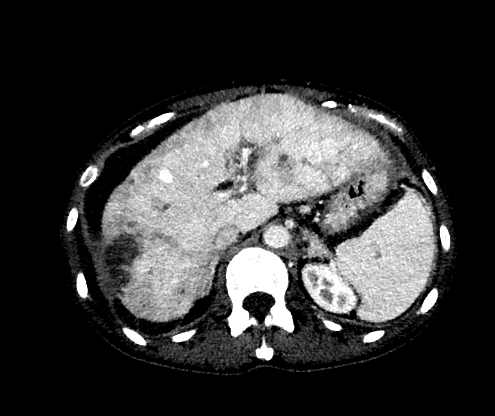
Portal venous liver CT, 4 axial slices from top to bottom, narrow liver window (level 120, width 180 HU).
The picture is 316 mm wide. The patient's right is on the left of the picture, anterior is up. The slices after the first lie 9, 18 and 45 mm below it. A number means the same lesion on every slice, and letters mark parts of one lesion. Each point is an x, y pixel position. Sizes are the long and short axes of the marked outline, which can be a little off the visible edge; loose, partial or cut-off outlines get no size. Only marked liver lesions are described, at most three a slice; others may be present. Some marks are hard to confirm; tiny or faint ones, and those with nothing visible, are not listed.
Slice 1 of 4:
Two marked liver lesions are seen on this slice. (1) Hypoattenuating mass in the right lobe, at (125, 248). (2) Hypoattenuating lesion in the liver, at (285, 166). Lesion 1's attenuation is about 60 HU; the adjacent liver is about 145 HU. It may consist of adjoining lesions.
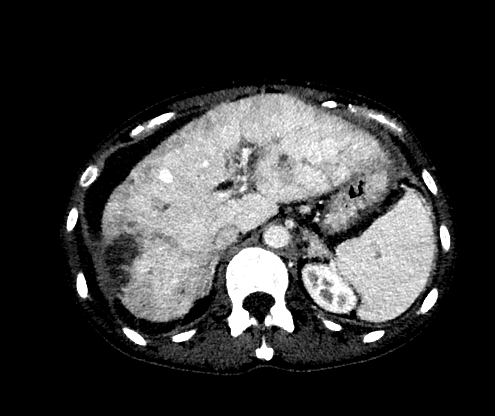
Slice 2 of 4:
Two marked liver lesions are seen on this slice. (1) Lobulated hypoattenuating lesion in the right liver lobe, at (118, 255). (2) 19 x 14 mm ovoid hypoattenuating focal lesion in the liver, at (284, 167). Lesion 1's attenuation is about 65 HU; the adjacent liver is about 150 HU. It shows heterogeneous contrast enhancement, from about 40 to 115 HU.
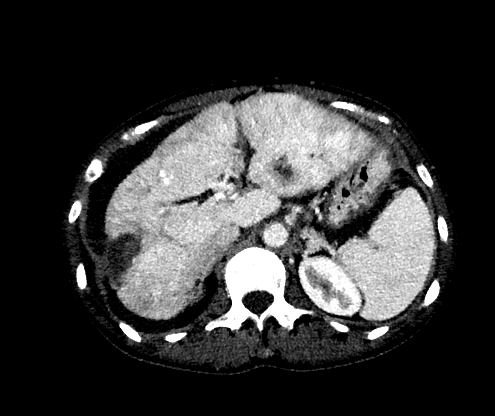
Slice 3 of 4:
At least two marked liver lesions are seen on this slice. (1) 39 x 22 mm hypoattenuating lesion in the right hepatic lobe, at (118, 256). (2) Oval hypoattenuating lesion, 19 x 15 mm, in the liver, at (282, 171). Lesion 1's attenuation is about 60 HU; the adjacent liver is about 155 HU.
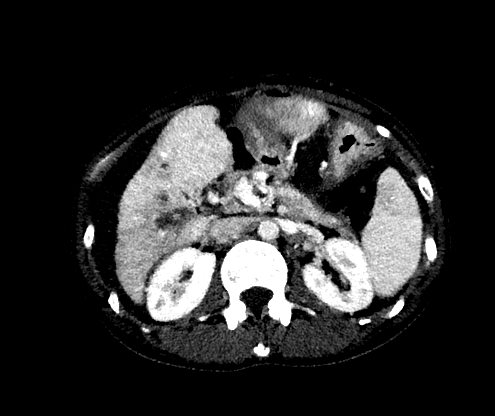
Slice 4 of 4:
(3) A hypoattenuating lesion is seen in the right lobe. Its attenuation is about 95 HU; the adjacent liver is about 155 HU. It enhances unevenly, from about 60 to 140 HU. It lies at (169, 216).
Impression: These slices show three marked liver lesions.